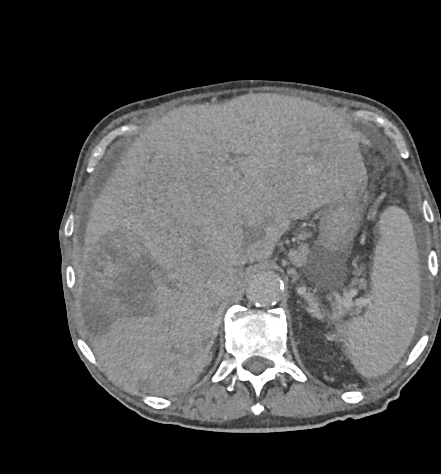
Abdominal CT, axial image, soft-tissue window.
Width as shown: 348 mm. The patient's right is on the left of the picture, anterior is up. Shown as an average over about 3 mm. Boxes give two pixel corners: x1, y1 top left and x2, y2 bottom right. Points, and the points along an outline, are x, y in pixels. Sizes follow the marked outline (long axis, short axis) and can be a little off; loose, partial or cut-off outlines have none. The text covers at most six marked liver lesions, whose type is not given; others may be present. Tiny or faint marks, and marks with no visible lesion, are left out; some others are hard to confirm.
This slice shows at least four marked liver lesions. (1) Large heterogeneous mass, mostly in the right hepatic lobe, at (148, 336). (2) Heterogeneous lesion, in the liver, at (197, 232). (3) Hypoattenuating lesion, in the left lobe, at (316, 155). It is larger on the slices below. (4) Hypoattenuating focal lesion, in the liver, at (215, 310). It is larger on the slices above.